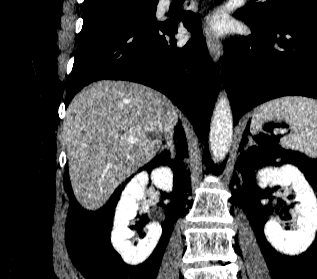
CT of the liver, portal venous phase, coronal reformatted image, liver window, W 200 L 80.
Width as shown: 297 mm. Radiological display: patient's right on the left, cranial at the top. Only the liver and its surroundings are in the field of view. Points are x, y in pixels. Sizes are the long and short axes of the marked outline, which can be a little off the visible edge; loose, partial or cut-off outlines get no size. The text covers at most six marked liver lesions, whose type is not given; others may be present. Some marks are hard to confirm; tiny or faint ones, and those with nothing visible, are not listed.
Findings: This plane shows two marked liver lesions. (1) 1.7 x 1.2 cm poorly enhancing, hypoattenuating focal lesion in the right liver lobe, at (156, 135). (2) Hypoattenuating lesion, 0.4 cm, in the right liver lobe, at (83, 132). Lesion 2 is too small to characterize. Lesion 1's attenuation is about 50 HU; the adjacent liver is about 95 HU.
IMPRESSION: Multiple liver lesions in the right lobe, up to 1.7 cm here.